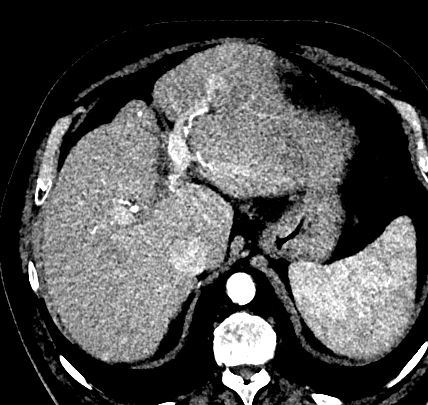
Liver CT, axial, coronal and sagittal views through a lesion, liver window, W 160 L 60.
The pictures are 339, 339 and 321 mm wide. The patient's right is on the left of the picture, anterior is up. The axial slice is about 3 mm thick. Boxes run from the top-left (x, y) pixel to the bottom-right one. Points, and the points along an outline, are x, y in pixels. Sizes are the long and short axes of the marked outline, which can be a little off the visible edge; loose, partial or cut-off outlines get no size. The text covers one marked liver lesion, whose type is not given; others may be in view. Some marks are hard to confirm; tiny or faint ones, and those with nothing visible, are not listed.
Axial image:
Hyperattenuating lesion in the left hepatic lobe. It measures about 95 HU against about 70 HU in the liver around it. It lies at (216, 85).
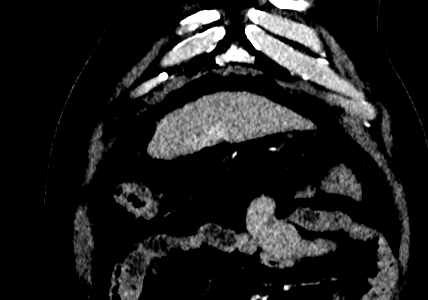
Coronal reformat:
Location on the image: (211, 132).
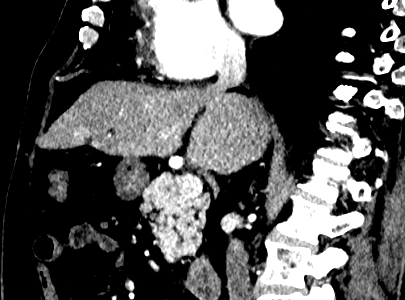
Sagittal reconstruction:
19 by 10 mm. Location on the image: (72, 127) to (93, 138).
Conclusion: Hyperattenuating lesion in the left hepatic lobe.